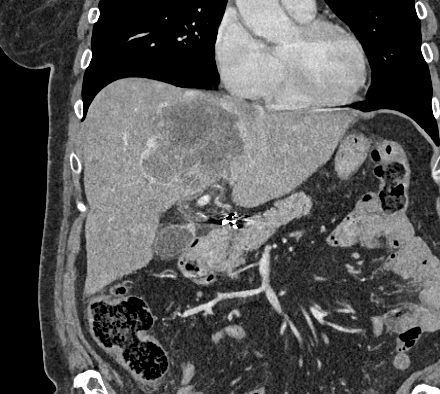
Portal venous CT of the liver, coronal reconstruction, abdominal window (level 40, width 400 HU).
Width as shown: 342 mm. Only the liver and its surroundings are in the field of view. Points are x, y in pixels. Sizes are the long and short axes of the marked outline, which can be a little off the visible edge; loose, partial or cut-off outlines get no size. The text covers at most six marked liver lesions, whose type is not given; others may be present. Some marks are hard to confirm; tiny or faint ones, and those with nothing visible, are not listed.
A large hypoattenuating lesion is seen in the liver. Its attenuation is about 45 HU; the adjacent liver is about 80 HU. It enhances only in part, measuring from about 15 to 95 HU. It lies at (200, 135).